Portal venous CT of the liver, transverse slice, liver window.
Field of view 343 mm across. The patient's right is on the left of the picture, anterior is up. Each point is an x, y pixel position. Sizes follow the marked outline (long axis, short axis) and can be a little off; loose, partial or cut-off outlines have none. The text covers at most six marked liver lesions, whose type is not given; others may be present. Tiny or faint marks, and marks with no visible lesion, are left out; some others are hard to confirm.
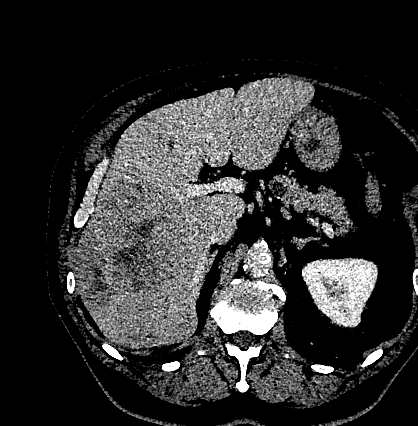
On this image: Two marked liver lesions are seen on this slice. (1) Large lesion with heterogeneous enhancement, mostly in the right hepatic lobe, at (138, 273). (2) 5 mm hypoattenuating lesion in the liver, at (170, 144). At this size, lesion 2 is too small to characterize.
Impression: Two liver lesions on this slice.